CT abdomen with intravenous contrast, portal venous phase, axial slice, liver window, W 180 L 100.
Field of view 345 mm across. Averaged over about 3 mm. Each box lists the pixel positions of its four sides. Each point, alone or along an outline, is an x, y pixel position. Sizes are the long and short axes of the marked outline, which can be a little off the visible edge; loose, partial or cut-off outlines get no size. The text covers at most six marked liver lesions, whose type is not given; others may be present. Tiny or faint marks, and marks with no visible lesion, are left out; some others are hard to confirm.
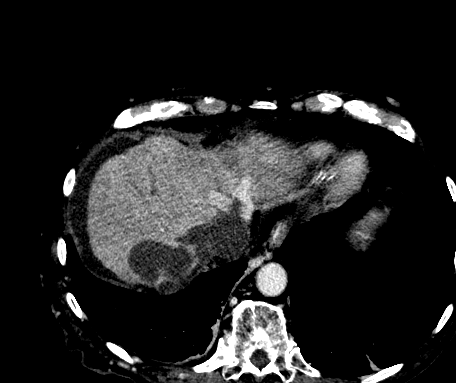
On this image: Hypoattenuating, poorly enhancing mass lesion in the liver, about 10.0 x 4.3 cm overall. It measures about 45 HU against about 105 HU in the liver around it. Its outline is notched, as when neighboring lesions touch. It is well defined. Outline: (236, 198) (246, 205) (241, 218) (247, 228) (246, 244) (239, 256) (198, 265) (199, 255) (186, 244) (183, 246) (193, 258) (189, 279) (168, 291) (161, 288) (159, 281) (144, 280) (133, 271) (129, 255) (135, 245) (153, 241) (180, 246) (175, 239) (225, 212).
Impression: Hypoattenuating, poorly enhancing mass lesion in the liver, 10.0 cm on this slice.